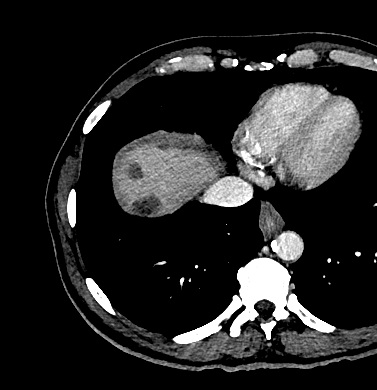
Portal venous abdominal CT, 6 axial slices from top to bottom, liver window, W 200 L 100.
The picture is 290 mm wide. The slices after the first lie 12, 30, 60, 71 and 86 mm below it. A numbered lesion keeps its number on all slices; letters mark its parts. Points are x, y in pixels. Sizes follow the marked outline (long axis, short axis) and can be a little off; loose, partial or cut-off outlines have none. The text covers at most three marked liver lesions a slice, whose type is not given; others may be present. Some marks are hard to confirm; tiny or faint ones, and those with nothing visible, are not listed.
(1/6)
There are three marked areas on this slice; they are parts of two liver lesions. (1) Poorly enhancing, hypoattenuating lesion, 22 by 15 mm, in the right liver lobe, subcapsular, at (149, 205). (2a) Hypoattenuating part in the liver, at (163, 142). This slice passes near its upper end. (2b) Rounded hypoattenuating part, in the right liver lobe, at (133, 170). It is larger on the slices below. Lesion 1 is hypoattenuating to the liver parenchyma by about 60 HU (45 versus 105 HU). It is well defined.
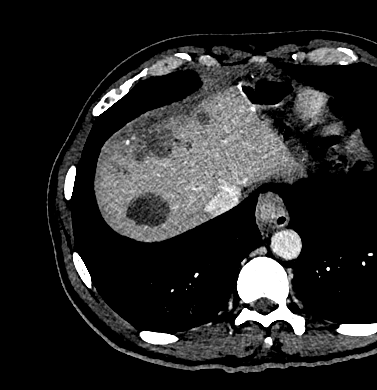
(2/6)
This slice shows at least three marked liver lesions. (2) Hypoattenuating mass lesion, mainly in the right lobe, abutting the liver capsule, at (150, 136). (1) Hypoattenuating lesion, 34 by 26 mm, in the right liver lobe, at (150, 209). (3) 10 by 9 mm poorly enhancing, hypoattenuating lesion in the liver, at (203, 117). Lesion 2 measures about 65 HU against about 105 HU in the liver around it.
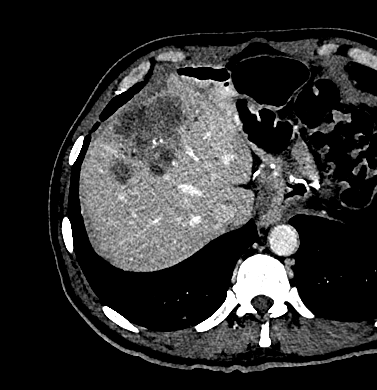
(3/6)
One marked liver lesion appears as two separate parts on this slice. (2a) 62 by 53 mm round hypoattenuating part mostly in the right hepatic lobe, at (148, 131). (2b) 19 by 18 mm round hypoattenuating part in the right liver lobe, at (122, 170). Part 2a's attenuation is about 65 HU; the adjacent liver is about 115 HU.
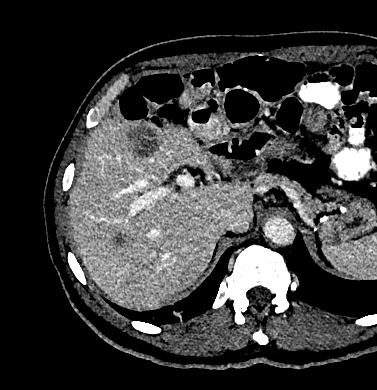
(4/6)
This slice shows two marked liver lesions. (2) Rounded hypoattenuating focal lesion mainly in the right lobe, at (144, 139). This slice passes near its lower end. (4) Rounded hypoattenuating focal lesion, 12 by 11 mm, in the right hepatic lobe, at (119, 240). Lesion 2's attenuation is about 70 HU; the adjacent liver is about 115 HU.
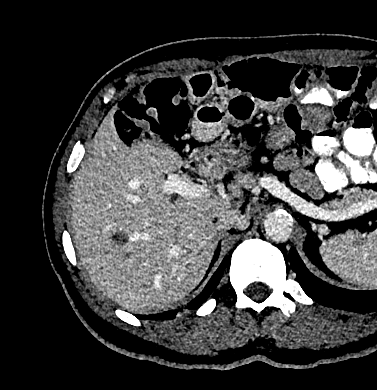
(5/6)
(4) This slice shows a round hypoattenuating, poorly enhancing focal lesion in the right liver lobe, about 13 by 12 mm. It is hypoattenuating to the liver parenchyma by about 60 HU (55 versus 115 HU). It is well defined. Position: (119, 239).
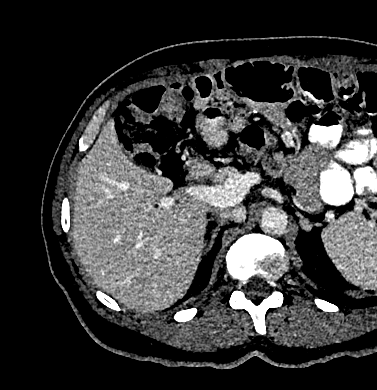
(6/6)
No focal liver lesion is marked on this slice. The liver measures about 115 HU.
IMPRESSION: Four marked liver lesions are seen on these slices.